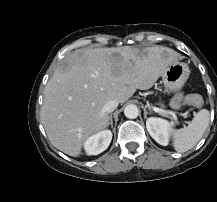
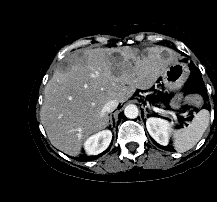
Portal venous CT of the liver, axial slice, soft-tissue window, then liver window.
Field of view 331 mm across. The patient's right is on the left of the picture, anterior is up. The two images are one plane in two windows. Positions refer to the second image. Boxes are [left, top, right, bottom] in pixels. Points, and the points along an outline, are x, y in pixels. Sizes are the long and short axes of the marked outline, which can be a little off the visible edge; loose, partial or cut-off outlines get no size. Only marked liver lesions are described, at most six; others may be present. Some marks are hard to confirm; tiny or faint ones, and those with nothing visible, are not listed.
- Findings: This slice shows three marked liver lesions. (1) Large hypoattenuating mass, mostly in the left hepatic lobe, at (118, 65). (2) Hypoattenuating lesion mainly in the right lobe, at (79, 59). (3) Rounded hypoattenuating lesion, 1.7 x 1.5 cm, in the left hepatic lobe, within [159, 50, 169, 59].
- Appearance: Lesion 1 is hypoattenuating to the liver parenchyma by about 20 HU (70 versus 90 HU). It could be a cluster of lesions or two adjacent lesions that have merged.
- Impression: Three liver lesions in both lobes on this slice. All are hypoattenuating to the liver.